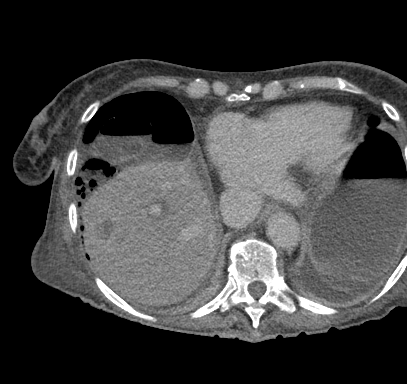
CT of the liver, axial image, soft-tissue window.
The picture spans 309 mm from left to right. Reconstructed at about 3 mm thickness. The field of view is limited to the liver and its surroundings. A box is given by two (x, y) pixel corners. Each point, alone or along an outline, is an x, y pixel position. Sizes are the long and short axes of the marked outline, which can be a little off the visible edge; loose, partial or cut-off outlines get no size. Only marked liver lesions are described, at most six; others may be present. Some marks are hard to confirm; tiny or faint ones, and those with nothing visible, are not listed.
A rounded hypoattenuating lesion is seen in the right liver lobe; it measures about 1.6 x 1.3 cm on this slice. Its attenuation is about 40 HU; the adjacent liver is about 70 HU. Position: (97, 219)-(114, 238).